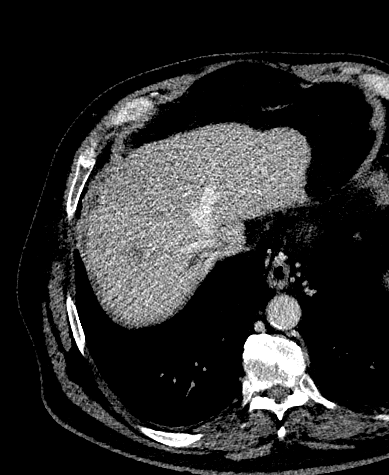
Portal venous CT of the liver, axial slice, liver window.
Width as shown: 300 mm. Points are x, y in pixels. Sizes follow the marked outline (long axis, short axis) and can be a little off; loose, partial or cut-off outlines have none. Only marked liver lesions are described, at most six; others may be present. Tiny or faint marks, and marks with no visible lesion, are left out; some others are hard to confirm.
- Findings: This slice shows a hypoattenuating focal lesion in the right hepatic lobe. This slice passes near its upper end.
- Position: It lies at (135, 253).
- Impression: Hypoattenuating focal lesion in the right hepatic lobe.